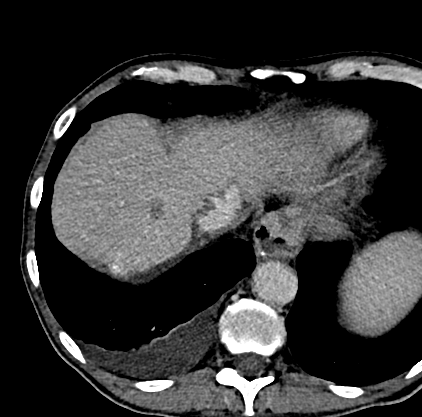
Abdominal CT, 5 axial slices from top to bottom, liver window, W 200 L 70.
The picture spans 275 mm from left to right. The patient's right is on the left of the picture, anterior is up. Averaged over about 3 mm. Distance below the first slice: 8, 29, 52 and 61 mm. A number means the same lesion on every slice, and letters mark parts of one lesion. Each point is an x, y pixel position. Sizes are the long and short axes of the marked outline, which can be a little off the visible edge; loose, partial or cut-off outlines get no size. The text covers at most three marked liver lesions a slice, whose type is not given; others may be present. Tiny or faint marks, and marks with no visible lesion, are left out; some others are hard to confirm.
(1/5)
(1) Oval hypoattenuating lesion in the liver, about 12 x 9 mm. Its attenuation is about 55 HU; the adjacent liver is about 85 HU. It lies at (156, 208).
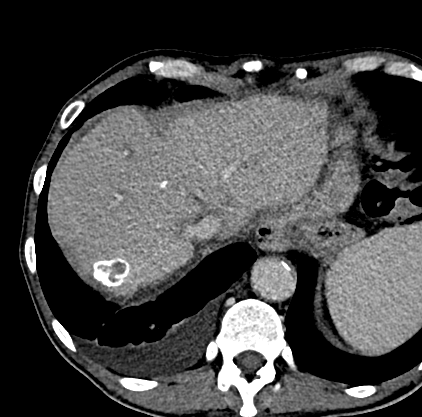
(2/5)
(2) There is a hyperattenuating lesion in the right lobe, posteriorly, measuring about 22 x 17 mm. It measures about 115 HU against about 80 HU in the liver around it.
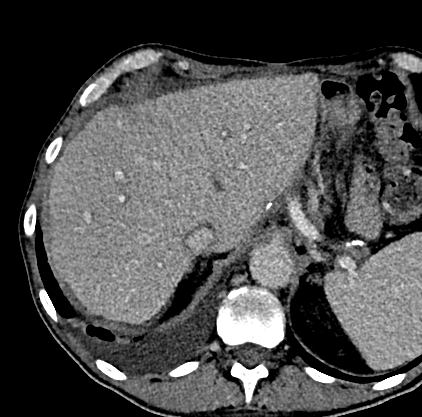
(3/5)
No liver lesion is outlined on this slice.
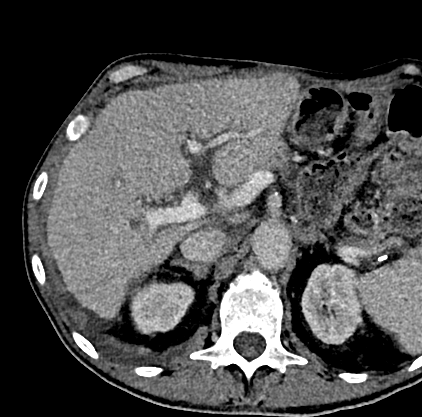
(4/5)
(3) Hypoattenuating lesion in the right lobe, about 6 mm. It is too small to characterize. It lies at (134, 224).
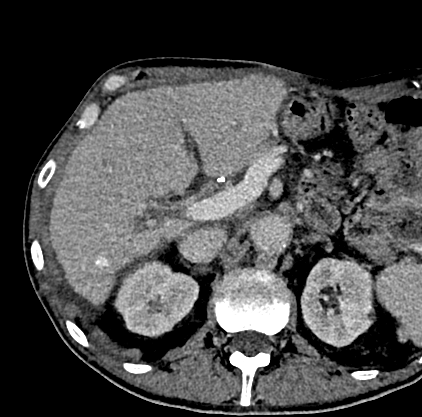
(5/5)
(4) There is a hyperattenuating lesion in the right hepatic lobe, toward the back. It lies at (100, 262).
Summary: The scan holds four marked liver lesions. The largest spans 22 mm transverse, 18 mm anteroposterior and 18 mm craniocaudal, volume about 3.3 mL.